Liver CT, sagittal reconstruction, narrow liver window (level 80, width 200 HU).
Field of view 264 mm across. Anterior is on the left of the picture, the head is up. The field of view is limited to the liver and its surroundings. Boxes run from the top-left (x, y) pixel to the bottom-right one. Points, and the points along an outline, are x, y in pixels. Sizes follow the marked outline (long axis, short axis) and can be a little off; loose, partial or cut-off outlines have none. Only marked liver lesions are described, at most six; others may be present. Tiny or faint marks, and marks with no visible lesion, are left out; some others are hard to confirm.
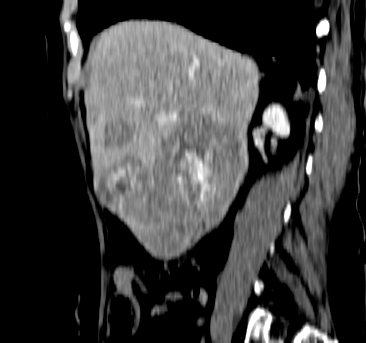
On this image: This plane shows two marked areas that join into one lesion outside it. (1a) Large hypoattenuating part, in the liver, subcapsular, at (196, 170). (1b) Hypoattenuating part, 24 x 20 mm, mainly in the left lobe, outline 119,118 121,118 122,121 126,121 126,124 129,125 129,141 127,142 127,145 124,146 124,148 106,148 106,146 103,145 103,135 106,125 109,124 109,121 118,121. Part 1a measures about 80 HU against about 100 HU in the liver around it. Its attenuation is heterogeneous, from about 65 to 120 HU.